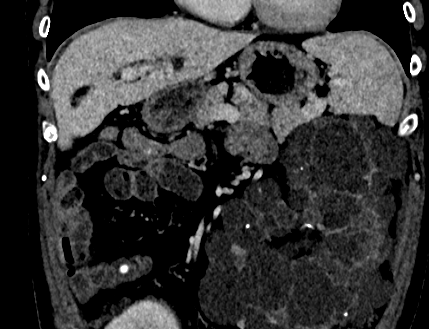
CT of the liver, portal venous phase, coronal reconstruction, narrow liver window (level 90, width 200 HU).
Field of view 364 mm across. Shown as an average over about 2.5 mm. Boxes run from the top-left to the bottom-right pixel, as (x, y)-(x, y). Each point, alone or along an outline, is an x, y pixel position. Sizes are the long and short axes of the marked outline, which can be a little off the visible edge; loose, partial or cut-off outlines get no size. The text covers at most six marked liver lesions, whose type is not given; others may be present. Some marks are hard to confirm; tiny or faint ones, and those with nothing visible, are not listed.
There is a hypoattenuating lesion in the liver, measuring about 13 x 10 mm. It is hypoattenuating to the liver parenchyma by about 85 HU (10 versus 95 HU). It is well circumscribed. Position: (171, 57)-(183, 70).